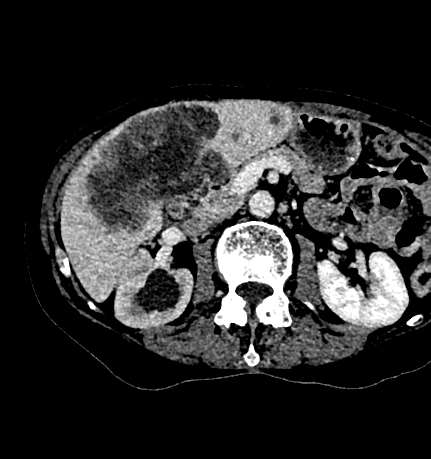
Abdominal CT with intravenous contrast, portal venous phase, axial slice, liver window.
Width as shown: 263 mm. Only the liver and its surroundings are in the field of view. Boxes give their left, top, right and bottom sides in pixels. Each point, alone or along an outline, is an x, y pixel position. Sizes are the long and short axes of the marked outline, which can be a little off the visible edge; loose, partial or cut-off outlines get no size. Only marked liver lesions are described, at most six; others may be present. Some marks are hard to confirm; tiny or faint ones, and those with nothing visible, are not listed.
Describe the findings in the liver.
This slice shows three marked liver lesions. (1) Poorly enhancing, hypoattenuating mass, 97 by 64 mm, mainly in the right lobe, outline (180, 104) (201, 105) (215, 114) (218, 127) (206, 147) (222, 158) (229, 176) (219, 177) (207, 190) (201, 186) (197, 197) (187, 206) (171, 207) (170, 211) (163, 204) (152, 205) (139, 229) (108, 229) (90, 208) (85, 190) (87, 175) (99, 159) (102, 147) (141, 114). (2) Round hypoattenuating, poorly enhancing lesion, in the left hepatic lobe, at (277, 119). This slice passes near its lower end. (3) Hypoattenuating lesion in the left lobe, at (236, 135). This slice passes near its lower end.
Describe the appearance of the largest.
Lesion 1 measures about 40 HU against about 100 HU in the liver around it.